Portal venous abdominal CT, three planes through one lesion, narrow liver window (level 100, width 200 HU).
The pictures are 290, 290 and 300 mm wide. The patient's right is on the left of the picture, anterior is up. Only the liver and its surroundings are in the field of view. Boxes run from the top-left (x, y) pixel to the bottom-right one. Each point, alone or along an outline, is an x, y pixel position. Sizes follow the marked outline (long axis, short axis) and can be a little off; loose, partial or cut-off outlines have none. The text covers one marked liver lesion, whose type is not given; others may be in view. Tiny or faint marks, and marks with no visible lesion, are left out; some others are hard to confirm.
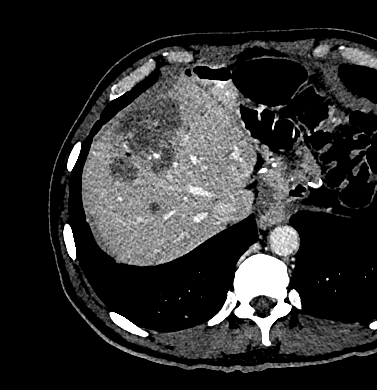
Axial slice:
A lobulated hypoattenuating lesion is seen mostly in the right hepatic lobe; it measures about 77 x 55 mm overall on this slice. Its attenuation is about 65 HU; the adjacent liver is about 115 HU. Its outline is notched, as when neighboring lesions touch. Outline: 159,97 168,97 177,101 182,121 176,131 175,153 171,165 162,171 155,172 148,165 134,160 133,163 137,169 136,177 129,182 115,179 110,172 109,165 113,159 126,155 115,131 116,120 122,113 138,103.
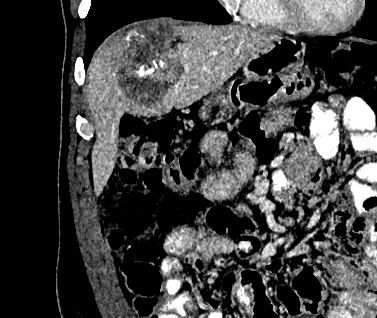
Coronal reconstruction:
69 x 52 mm. Its edge follows 162,20 170,22 173,26 175,44 174,55 181,63 183,71 180,75 174,77 171,80 169,86 160,100 151,106 138,105 132,102 124,95 116,76 118,59 123,47 122,36 124,31 130,26 139,23.
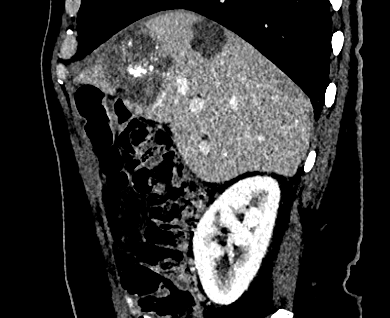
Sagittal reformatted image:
65 x 56 mm. Its outline runs through 137,22 145,23 155,35 159,43 160,49 172,59 172,65 167,69 164,74 165,80 163,89 148,105 139,105 132,103 119,95 112,87 107,85 102,80 98,58 99,52 103,47 122,31.
Summary: The lesion is 6.7 x 6.8 x 7.0 cm in extent (transverse x anteroposterior x craniocaudal), about 100 mL.